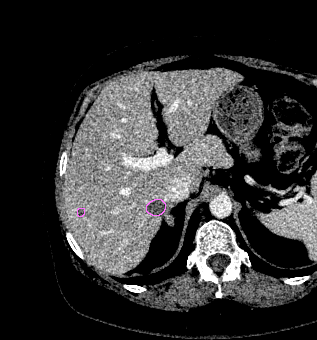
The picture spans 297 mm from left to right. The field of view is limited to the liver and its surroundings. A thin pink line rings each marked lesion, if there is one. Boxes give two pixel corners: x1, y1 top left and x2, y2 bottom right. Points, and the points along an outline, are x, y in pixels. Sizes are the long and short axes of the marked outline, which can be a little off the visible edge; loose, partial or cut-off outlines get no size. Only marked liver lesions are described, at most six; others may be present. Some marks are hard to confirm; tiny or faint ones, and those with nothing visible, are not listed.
Portal venous liver CT, axial image, liver window.
On this image: This slice shows two marked liver lesions. (1) Poorly enhancing, hypoattenuating lesion, 1.7 x 1.4 cm, in the right lobe, at (156, 207). (2) 0.7 cm hypoattenuating lesion in the right lobe, at (81, 211). At this size, lesion 2 is too small to characterize. Lesion 1 measures about 50 HU against about 95 HU in the liver around it.
Summary: Multiple liver lesions in the right lobe, up to 1.7 cm here.